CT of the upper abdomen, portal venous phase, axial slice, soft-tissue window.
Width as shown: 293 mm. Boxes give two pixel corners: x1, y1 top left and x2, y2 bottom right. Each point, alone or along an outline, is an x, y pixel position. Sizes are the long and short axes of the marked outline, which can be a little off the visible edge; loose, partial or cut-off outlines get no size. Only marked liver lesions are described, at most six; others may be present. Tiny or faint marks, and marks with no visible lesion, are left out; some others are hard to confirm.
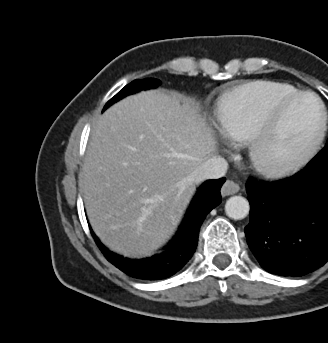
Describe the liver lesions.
There is a hypoattenuating lesion in the left lobe, measuring about 5 mm. It is too small to characterize.
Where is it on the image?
Position: x1=179 y1=101 x2=183 y2=105.